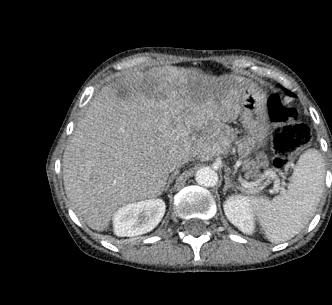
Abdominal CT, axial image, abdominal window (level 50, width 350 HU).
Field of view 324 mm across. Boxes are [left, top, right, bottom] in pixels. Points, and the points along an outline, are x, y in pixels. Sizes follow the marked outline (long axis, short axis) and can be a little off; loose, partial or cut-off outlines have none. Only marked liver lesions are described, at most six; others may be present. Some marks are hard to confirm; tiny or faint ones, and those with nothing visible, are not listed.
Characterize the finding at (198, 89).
Hypoattenuating lesion in the left lobe. It is hypoattenuating to the liver parenchyma by about 30 HU (50 versus 80 HU).
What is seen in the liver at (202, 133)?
Hypoattenuating lesion in the liver. Its attenuation is about 60 HU; the adjacent liver is about 85 HU.
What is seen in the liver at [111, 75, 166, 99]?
Hypoattenuating mass in the liver, about 56 by 24 mm. It is hypoattenuating to the liver parenchyma by about 30 HU (55 versus 85 HU).